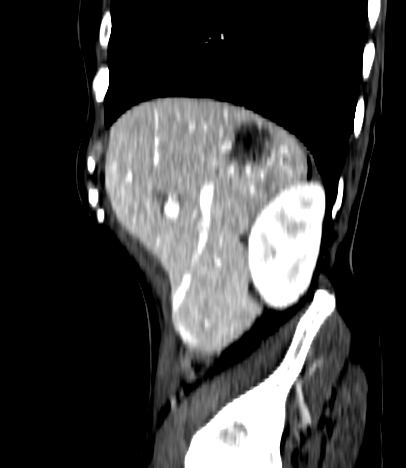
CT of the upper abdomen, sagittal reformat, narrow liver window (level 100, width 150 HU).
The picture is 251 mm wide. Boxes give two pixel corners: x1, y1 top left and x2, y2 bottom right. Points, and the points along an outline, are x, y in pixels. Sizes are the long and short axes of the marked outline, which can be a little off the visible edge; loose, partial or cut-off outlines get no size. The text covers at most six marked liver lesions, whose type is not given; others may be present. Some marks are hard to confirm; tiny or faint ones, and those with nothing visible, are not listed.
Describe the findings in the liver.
There is a hypoattenuating mass in the right liver lobe, posteriorly, measuring about 30 by 27 mm.
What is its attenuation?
It is hypoattenuating to the liver parenchyma by about 70 HU (50 versus 120 HU). Its attenuation is heterogeneous, from about 25 to 85 HU.
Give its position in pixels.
It lies within x1=229 y1=121 x2=271 y2=165.